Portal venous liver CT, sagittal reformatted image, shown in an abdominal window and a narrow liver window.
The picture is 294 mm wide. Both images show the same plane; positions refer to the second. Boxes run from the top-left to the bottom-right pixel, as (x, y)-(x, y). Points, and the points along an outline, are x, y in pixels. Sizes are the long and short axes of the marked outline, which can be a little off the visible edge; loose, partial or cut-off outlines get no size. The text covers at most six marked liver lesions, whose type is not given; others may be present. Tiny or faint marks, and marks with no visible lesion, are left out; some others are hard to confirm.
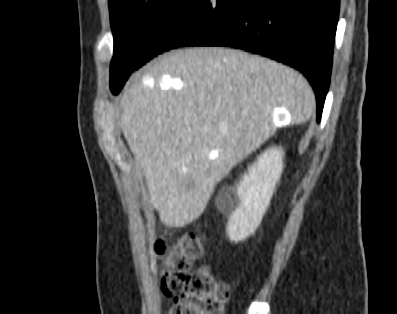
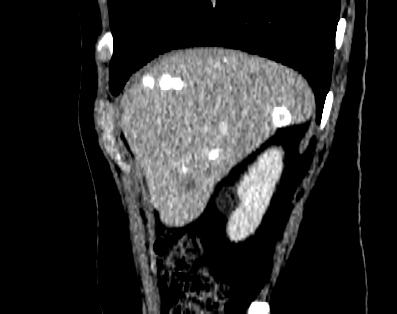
This plane shows five marked liver lesions. (1) Markedly hyperattenuating lesion, 16 x 14 mm, in the right lobe, toward the back, subcapsular, outline (280, 105) (284, 105) (284, 107) (288, 108) (288, 110) (290, 111) (289, 123) (283, 123) (282, 126) (278, 126) (278, 124) (274, 123) (273, 121) (275, 108) (279, 108). (2) Markedly hyperattenuating lesion, 16 x 10 mm, in the right hepatic lobe, outline (163, 76) (172, 76) (173, 78) (179, 78) (182, 85) (180, 86) (180, 88) (163, 88) (163, 86) (161, 85). (3) Poorly enhancing, hypoattenuating lesion, 11 x 11 mm, in the right lobe, outline (185, 178) (192, 178) (192, 180) (195, 181) (196, 184) (195, 188) (190, 188) (189, 191) (186, 191) (186, 189) (183, 188) (182, 185) (182, 181) (184, 181). (4) Markedly hyperattenuating focal lesion in the right lobe, at (214, 153). (5) Hyperattenuating lesion in the right liver lobe, toward the front, at (147, 82). Lesion 1 contains markedly hyperattenuating material (over 300 HU) at (278, 110).